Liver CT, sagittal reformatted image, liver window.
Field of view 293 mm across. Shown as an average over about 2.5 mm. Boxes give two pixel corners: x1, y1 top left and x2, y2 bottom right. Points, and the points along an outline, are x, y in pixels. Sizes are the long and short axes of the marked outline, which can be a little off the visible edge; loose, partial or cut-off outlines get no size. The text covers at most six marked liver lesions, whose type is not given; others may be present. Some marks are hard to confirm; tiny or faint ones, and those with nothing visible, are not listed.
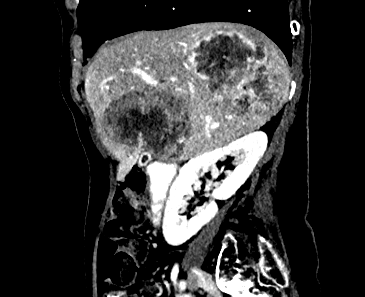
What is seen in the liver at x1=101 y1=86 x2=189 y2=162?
Rounded hypoattenuating mass mainly in the right lobe, about 74 x 64 mm. It is hypoattenuating to the liver parenchyma by about 55 HU (80 versus 135 HU). Its attenuation is heterogeneous, from about 30 to 120 HU.
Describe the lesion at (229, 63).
Large lobulated hypoattenuating mass lesion in the right hepatic lobe. It measures about 80 HU against about 125 HU in the liver around it. Its attenuation is heterogeneous, from about 35 to 150 HU. Its outline is notched, as when neighboring lesions touch.